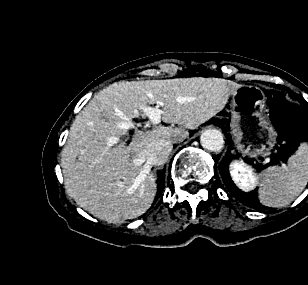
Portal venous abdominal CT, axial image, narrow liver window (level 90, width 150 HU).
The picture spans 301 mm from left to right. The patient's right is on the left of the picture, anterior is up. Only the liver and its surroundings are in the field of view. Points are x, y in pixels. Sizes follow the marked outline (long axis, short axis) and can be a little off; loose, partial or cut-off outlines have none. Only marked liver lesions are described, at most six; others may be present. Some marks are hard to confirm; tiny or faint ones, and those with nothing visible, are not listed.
This slice shows a hypoattenuating lesion in the right hepatic lobe, about 0.4 cm. It is too small to characterize. Location on the image: (77, 158).